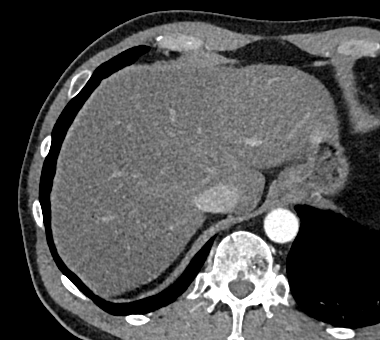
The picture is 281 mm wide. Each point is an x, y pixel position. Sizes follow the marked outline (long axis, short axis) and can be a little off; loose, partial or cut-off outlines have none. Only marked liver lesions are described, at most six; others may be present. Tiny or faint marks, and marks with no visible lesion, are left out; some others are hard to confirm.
CT abdomen, transverse slice, abdominal window (level 50, width 400 HU).
- Findings: There is a lesion in the left hepatic lobe, subcapsular.
- Position: It lies at (316, 136).
- Impression: Lesion in the left hepatic lobe on this slice.